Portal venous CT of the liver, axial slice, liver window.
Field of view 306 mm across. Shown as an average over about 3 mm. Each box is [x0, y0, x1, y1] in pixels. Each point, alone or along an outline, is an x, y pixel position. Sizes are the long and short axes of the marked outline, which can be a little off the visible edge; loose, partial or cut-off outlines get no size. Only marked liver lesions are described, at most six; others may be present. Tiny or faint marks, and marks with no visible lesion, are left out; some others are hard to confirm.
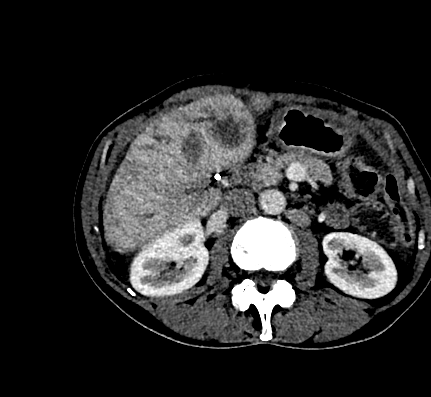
Findings: There is a hypoattenuating, poorly enhancing mass in the liver. It is hypoattenuating to the liver parenchyma by about 30 HU (55 versus 85 HU). It may consist of adjoining lesions. It lies at (225, 128).
Conclusion: Hypoattenuating, poorly enhancing mass in the liver.